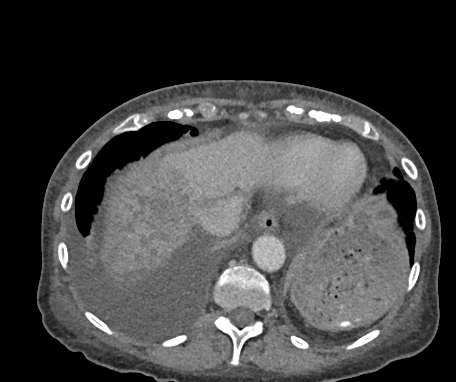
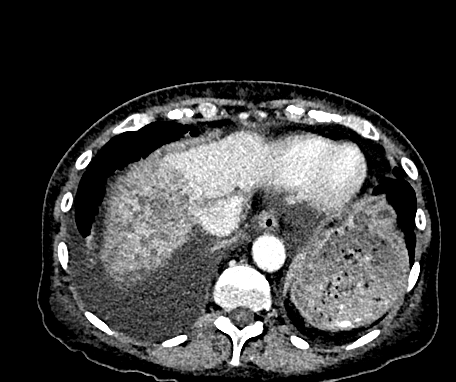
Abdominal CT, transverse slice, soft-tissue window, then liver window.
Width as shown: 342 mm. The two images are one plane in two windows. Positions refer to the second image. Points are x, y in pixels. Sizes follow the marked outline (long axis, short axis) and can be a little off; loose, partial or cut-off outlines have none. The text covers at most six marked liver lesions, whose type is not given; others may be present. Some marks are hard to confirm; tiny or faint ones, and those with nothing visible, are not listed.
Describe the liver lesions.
There is a large nearly isoattenuating mass lesion in the liver.
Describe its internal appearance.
Its attenuation is about 55 HU; the adjacent liver is about 60 HU.
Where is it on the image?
Position: (162, 213).